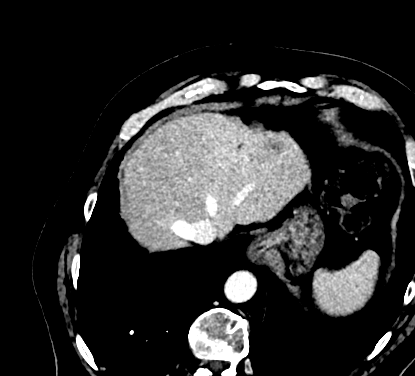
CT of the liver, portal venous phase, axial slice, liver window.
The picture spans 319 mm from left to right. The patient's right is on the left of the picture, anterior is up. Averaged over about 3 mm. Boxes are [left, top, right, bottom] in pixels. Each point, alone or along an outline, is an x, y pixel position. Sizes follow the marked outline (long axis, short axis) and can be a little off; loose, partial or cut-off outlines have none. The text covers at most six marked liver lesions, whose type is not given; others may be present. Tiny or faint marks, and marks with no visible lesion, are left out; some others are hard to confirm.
This slice shows a hypoattenuating focal lesion in the left liver lobe. Its attenuation is about 65 HU; the adjacent liver is about 100 HU. Location on the image: (275, 146).